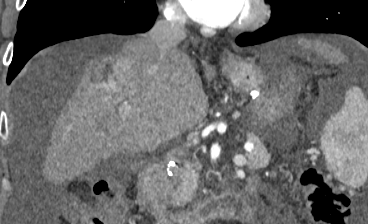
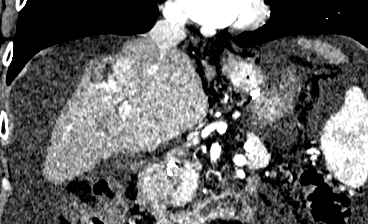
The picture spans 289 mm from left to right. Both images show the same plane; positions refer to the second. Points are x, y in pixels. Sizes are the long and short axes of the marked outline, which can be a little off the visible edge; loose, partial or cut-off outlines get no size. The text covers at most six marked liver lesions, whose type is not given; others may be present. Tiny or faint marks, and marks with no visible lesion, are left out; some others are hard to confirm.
CT of the upper abdomen, coronal reconstruction, shown in an abdominal window and a narrow liver window.
Heterogeneous lesion in the right liver lobe. It is heterogeneous, ranging from about 5 to 95 HU. It lies at (101, 76).